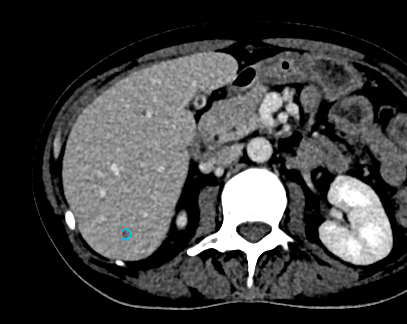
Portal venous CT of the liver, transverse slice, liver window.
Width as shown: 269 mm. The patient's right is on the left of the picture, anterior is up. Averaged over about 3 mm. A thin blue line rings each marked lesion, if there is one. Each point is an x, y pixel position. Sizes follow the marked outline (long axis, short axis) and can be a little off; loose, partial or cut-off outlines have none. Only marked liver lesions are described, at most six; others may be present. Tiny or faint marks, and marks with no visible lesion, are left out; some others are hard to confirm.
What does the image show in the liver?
There is a hypoattenuating lesion in the right lobe, posteriorly, measuring about 0.6 cm. At this size it is too small to characterize.